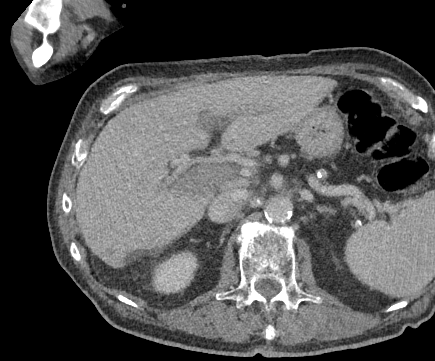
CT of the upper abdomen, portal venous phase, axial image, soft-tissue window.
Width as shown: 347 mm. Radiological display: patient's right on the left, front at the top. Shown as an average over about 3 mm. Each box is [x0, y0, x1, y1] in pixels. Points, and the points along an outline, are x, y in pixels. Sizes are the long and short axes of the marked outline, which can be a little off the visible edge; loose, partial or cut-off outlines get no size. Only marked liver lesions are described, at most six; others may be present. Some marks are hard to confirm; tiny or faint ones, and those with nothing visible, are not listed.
A lobulated hypoattenuating lesion is seen in the liver. It measures about 50 HU against about 75 HU in the liver around it. It may consist of adjoining lesions. It lies at (188, 184).